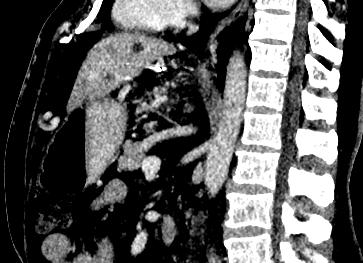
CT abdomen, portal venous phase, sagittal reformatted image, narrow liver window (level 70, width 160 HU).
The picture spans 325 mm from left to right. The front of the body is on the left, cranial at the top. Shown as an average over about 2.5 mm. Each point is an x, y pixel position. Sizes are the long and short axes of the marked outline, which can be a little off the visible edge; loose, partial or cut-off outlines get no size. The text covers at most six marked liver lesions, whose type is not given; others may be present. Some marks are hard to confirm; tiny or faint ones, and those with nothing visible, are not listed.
- Findings: This plane shows a rounded hypoattenuating focal lesion in the liver, about 10 x 9 mm.
- Appearance: It is hypoattenuating to the liver parenchyma by about 65 HU (20 versus 85 HU). It is well defined.
- Position: (137, 47).
- Impression: Rounded hypoattenuating focal lesion in the liver, up to 1.0 cm here.